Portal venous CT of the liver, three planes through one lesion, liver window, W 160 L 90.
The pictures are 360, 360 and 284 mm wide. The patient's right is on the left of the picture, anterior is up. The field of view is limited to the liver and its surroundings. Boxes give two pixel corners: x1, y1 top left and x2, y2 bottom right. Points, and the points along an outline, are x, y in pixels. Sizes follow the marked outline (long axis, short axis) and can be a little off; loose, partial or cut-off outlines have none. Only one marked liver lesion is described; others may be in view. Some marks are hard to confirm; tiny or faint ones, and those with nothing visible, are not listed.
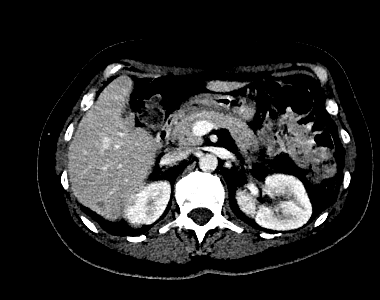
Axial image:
There is a rounded poorly enhancing, hypoattenuating lesion in the right hepatic lobe, toward the front, measuring about 12 by 10 mm. It is hypoattenuating to the liver parenchyma by about 50 HU (55 versus 105 HU). It lies within x1=121 y1=107 x2=131 y2=118.
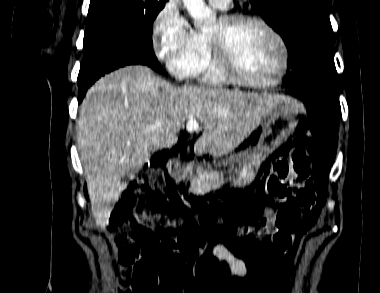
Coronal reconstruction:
Position: (126, 178).
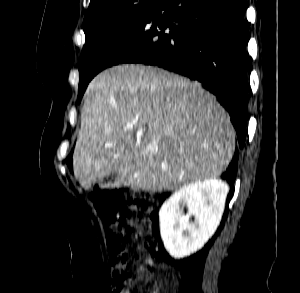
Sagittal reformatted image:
Position: (113, 177).
Summary: Rounded poorly enhancing, hypoattenuating lesion in the right hepatic lobe.